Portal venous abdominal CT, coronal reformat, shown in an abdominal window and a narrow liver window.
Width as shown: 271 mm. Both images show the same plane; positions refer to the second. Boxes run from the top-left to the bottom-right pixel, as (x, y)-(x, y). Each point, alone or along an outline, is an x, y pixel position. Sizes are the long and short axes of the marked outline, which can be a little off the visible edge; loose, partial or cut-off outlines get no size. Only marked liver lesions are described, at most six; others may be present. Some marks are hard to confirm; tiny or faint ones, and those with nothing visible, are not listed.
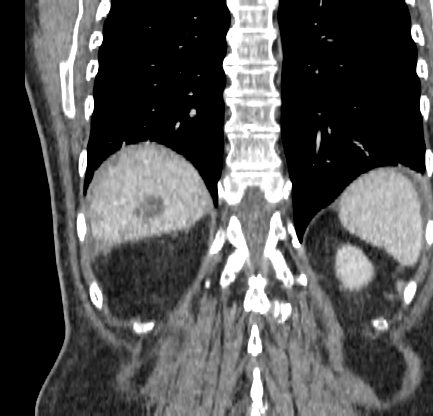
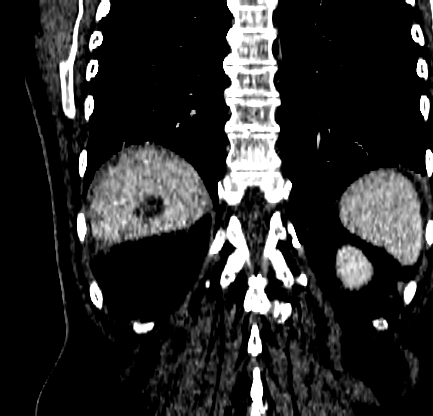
This plane shows a hypoattenuating, poorly enhancing lesion in the right hepatic lobe, about 2.0 x 1.5 cm. Its attenuation is about 45 HU; the adjacent liver is about 125 HU. It is well defined. Position: (135, 195)-(164, 223).